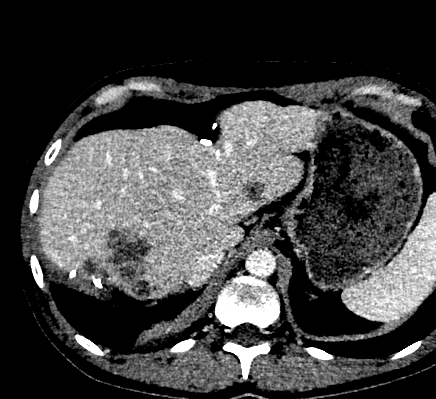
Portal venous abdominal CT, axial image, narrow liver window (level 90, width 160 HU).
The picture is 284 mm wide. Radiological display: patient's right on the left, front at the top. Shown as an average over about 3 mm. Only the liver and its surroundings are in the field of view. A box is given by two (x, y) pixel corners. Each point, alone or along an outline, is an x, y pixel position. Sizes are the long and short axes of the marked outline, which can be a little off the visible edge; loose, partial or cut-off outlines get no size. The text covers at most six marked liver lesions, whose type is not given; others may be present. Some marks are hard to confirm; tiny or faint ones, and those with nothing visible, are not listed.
On this image: Two marked liver lesions are seen on this slice. (1) Lobulated hypoattenuating mass in the right lobe, posteriorly, at (126, 259). (2) Rounded hypoattenuating, poorly enhancing lesion, 12 by 12 mm, in the liver, within (245, 183)-(262, 199). Lesion 1's attenuation is about 65 HU; the adjacent liver is about 110 HU. It enhances only in part, measuring from about 35 to 95 HU. Its outline is notched, as when neighboring lesions touch.
Conclusion: Multiple liver lesions.